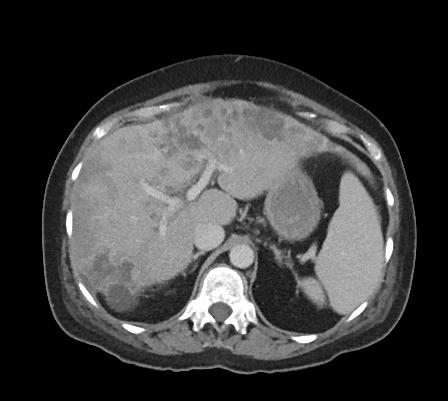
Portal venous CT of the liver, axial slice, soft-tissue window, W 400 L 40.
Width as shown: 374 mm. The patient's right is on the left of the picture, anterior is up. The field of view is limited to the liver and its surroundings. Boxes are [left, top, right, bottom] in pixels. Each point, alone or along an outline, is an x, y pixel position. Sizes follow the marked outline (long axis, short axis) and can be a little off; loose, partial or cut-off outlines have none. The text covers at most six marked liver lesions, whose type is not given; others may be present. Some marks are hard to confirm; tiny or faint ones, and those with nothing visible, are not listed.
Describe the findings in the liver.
This slice shows at least four marked areas, which belong to at least three liver lesions. (1) Large hypoattenuating lesion, mainly in the left lobe, at (179, 135). (2a) Large lobulated hypoattenuating part, in the right lobe, subcapsular, at (114, 276). (2b) Hypoattenuating part in the right lobe, at (92, 168). (3) 7 mm hypoattenuating focal lesion in the liver, within [160, 168, 167, 174]. At this size, lesion 3 is too small to characterize.
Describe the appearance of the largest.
Lesion 1 is hypoattenuating to the liver parenchyma by about 25 HU (55 versus 80 HU). It enhances only in part, measuring from about 20 to 80 HU. Its outline is notched, as when neighboring lesions touch.